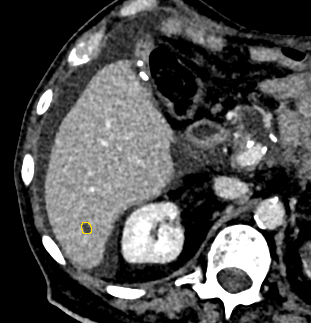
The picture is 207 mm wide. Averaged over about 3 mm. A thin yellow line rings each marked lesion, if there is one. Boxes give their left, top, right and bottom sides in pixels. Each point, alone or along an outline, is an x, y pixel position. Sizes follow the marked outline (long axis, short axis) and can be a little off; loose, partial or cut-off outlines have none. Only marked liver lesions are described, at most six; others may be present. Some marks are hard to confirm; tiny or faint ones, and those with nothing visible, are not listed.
CT of the upper abdomen with intravenous contrast, portal venous phase, axial image, liver window, W 200 L 70.
Findings: This slice shows a hypoattenuating focal lesion in the right liver lobe, toward the back, about 0.7 cm.
Conclusion: Hypoattenuating focal lesion in the right liver lobe, 7 mm on this slice.